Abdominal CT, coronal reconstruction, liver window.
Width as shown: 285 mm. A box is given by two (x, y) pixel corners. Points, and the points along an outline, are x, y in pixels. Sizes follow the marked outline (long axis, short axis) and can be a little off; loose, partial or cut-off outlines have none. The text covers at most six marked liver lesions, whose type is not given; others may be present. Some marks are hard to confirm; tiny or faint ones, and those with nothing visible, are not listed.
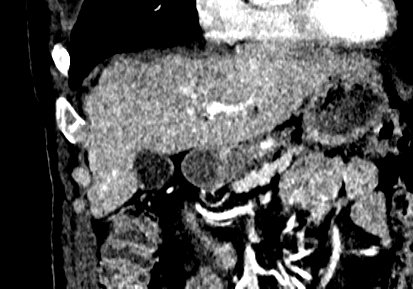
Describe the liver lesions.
This plane shows a hypoattenuating focal lesion in the left liver lobe.
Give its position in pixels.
Position: (253, 111).